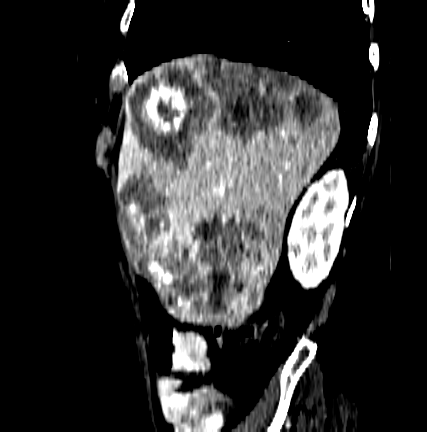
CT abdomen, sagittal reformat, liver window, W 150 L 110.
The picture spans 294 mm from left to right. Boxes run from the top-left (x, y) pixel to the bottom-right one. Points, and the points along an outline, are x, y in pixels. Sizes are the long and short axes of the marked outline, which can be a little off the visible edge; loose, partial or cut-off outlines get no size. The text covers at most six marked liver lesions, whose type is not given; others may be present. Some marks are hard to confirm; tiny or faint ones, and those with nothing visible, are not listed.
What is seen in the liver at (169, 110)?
Large lobulated heterogeneous lesion mainly in the right lobe, abutting the liver capsule. Its attenuation is heterogeneous, from about 60 to 185 HU. It could be a cluster of lesions or two adjacent lesions that have merged.
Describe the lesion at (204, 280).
Large hypoattenuating mass mainly in the right lobe. It measures about 105 HU against about 135 HU in the liver around it. Its attenuation is heterogeneous, from about 60 to 160 HU. Its outline is notched, as when neighboring lesions touch.